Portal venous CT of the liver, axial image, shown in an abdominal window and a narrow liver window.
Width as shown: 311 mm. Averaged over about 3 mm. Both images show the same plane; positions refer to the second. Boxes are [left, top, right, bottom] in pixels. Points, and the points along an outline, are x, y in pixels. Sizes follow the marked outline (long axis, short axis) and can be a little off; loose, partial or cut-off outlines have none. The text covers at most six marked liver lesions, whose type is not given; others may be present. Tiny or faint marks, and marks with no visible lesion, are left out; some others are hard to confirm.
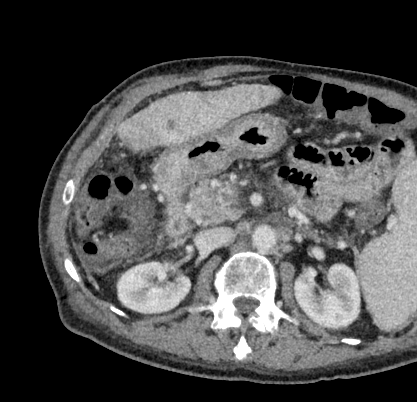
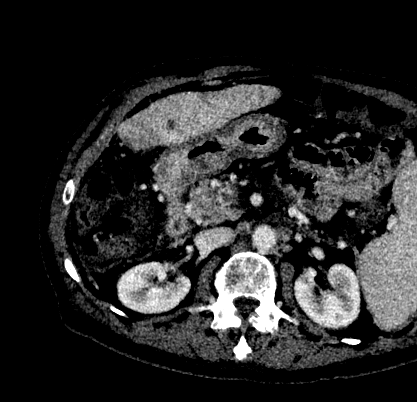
- Findings: There is a hypoattenuating lesion in the liver, measuring about 6 mm. At this size it is too small to characterize.
- Position: It lies within [168, 121, 174, 128].
- Impression: Hypoattenuating lesion, 6 mm, in the liver.